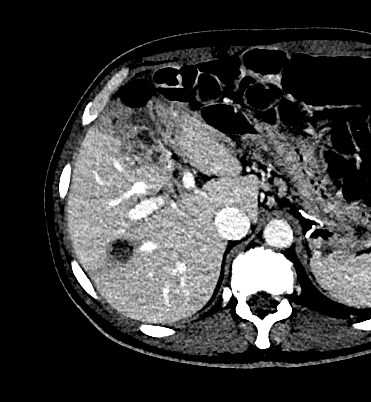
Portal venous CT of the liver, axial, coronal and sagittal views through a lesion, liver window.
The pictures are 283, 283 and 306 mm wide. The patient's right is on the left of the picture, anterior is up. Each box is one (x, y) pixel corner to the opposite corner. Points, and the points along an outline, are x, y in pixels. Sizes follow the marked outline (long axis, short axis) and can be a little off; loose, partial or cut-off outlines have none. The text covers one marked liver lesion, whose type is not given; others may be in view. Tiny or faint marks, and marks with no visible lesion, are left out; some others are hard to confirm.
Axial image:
A rounded hypoattenuating lesion is seen in the right liver lobe; it measures about 2.2 x 1.9 cm on this slice. It measures about 55 HU against about 120 HU in the liver around it. It enhances only in part, measuring from about 30 to 90 HU. Outline: 117,239 125,239 129,241 133,247 130,258 124,263 112,263 107,258 107,251 109,245.
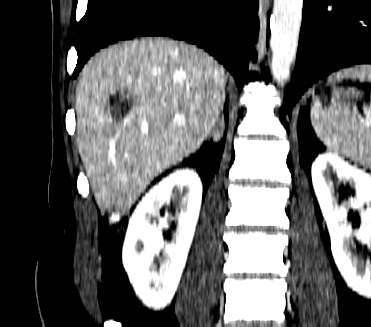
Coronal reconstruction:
2.2 x 2.0 cm. Its outline runs through 115,91 126,91 126,94 130,95 130,97 132,98 131,109 129,110 129,113 125,114 125,117 112,117 112,114 108,109 107,102 109,95 114,95.
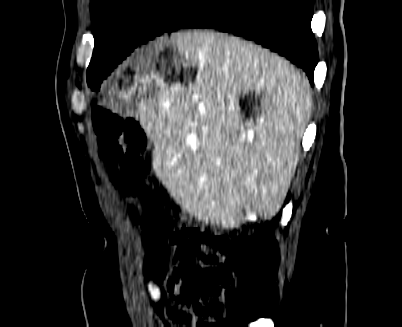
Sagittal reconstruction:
2.3 x 2.1 cm. Outline: 246,91 258,91 258,94 262,95 263,109 261,110 259,117 242,117 242,114 240,113 239,95 245,95.
Impression: The lesion has a longest axial diameter of 22 mm over all slices, spans 21 mm from top to bottom and holds about 4.7 mL.